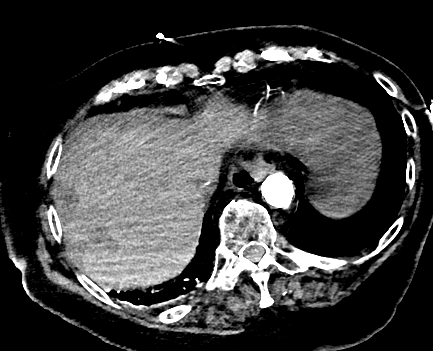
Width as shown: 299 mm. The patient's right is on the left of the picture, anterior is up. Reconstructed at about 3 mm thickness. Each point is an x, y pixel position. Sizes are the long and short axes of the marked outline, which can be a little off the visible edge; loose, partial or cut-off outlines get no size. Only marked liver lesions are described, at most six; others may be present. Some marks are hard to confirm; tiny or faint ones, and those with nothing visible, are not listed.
CT of the upper abdomen, axial image, liver window, W 180 L 40.
Description: There is a heterogeneous focal lesion in the right hepatic lobe. Location on the image: (69, 206).
Summary: Heterogeneous focal lesion in the right hepatic lobe on this slice.